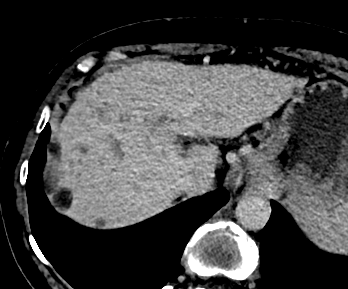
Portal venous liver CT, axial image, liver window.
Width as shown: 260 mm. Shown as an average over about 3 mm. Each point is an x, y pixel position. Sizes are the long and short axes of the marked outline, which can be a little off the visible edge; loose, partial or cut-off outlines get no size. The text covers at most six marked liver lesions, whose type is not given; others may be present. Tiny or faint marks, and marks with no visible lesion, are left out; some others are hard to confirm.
Description: This slice shows at least three marked liver lesions. (1) 16 x 14 mm hypoattenuating lesion in the right liver lobe, toward the back, at (63, 197). (2) 5 mm hypoattenuating lesion in the right liver lobe, toward the back, at (100, 222). (3) Hypoattenuating focal lesion in the left lobe, at (295, 91). At this size, lesion 2 is too small to characterize. Lesion 1 measures about 15 HU against about 95 HU in the liver around it.
IMPRESSION: Multiple liver lesions in both lobes, up to 1.6 cm here. All are hypoattenuating to the liver.